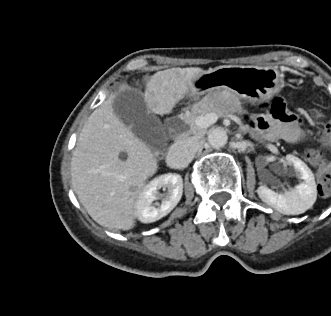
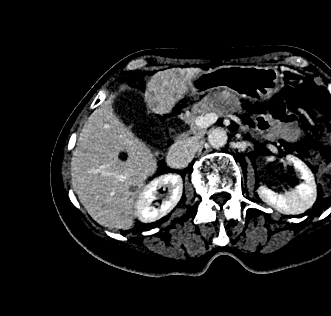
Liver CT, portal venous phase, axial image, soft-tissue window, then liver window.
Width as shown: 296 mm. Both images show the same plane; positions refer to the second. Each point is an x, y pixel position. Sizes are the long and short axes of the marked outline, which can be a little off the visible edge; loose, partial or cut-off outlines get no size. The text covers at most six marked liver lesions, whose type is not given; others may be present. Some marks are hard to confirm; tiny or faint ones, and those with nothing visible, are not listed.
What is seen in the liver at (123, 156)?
Hypoattenuating lesion in the right liver lobe, about 9 mm.
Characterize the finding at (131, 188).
Hypoattenuating lesion in the right hepatic lobe.